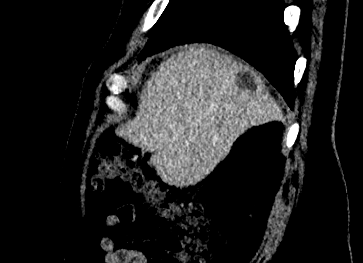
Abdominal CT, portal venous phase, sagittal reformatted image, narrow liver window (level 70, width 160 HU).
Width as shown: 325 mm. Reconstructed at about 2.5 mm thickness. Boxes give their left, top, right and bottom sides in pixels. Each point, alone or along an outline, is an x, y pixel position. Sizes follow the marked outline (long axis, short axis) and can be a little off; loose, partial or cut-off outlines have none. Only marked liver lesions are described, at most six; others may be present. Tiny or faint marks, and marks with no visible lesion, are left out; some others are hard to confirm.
Findings: A round hypoattenuating lesion is seen in the liver; it measures about 22 x 19 mm on this plane. Its attenuation is about 30 HU; the adjacent liver is about 80 HU. Its outline runs through (239, 71) (250, 71) (253, 74) (256, 83) (255, 89) (253, 90) (241, 89) (236, 86) (235, 78) (236, 74).
Conclusion: Round hypoattenuating lesion in the liver, up to 2.2 cm here.